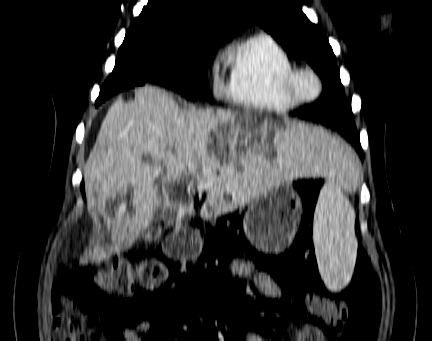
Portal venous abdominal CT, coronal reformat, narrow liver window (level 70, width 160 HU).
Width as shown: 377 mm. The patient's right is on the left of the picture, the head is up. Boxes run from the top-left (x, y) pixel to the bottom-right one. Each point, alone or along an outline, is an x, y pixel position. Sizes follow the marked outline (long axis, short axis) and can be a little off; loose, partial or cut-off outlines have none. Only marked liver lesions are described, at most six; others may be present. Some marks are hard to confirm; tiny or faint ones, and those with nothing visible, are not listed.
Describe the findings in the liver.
There are at least eight marked areas on this plane; they are parts of at least four liver lesions. (1a) Lobulated hypoattenuating, poorly enhancing part, 74 x 55 mm overall, in the left lobe, outline 234,106 252,106 260,112 283,117 285,128 281,128 275,137 276,154 272,162 263,154 248,151 242,157 241,171 231,171 230,168 220,168 216,160 206,154 209,132 215,132 220,123 228,119. (1b) Lobulated hypoattenuating part in the liver, at (175, 193). (1c) Large hypoattenuating part, mainly in the right lobe, at (121, 207). (2) 13 x 11 mm hypoattenuating focal lesion in the liver, outline 126,89 131,89 131,91 134,92 133,99 131,99 130,102 124,102 124,100 122,99 122,94 123,92 126,91. (1d) 11 x 9 mm round hypoattenuating, poorly enhancing part in the liver, outline 144,152 146,152 147,155 150,155 151,162 142,162 141,157 144,154. (3) Mildly hypoattenuating lesion in the left hepatic lobe, at (211, 209).
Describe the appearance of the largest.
Part 1a measures about 55 HU against about 90 HU in the liver around it. It could be a cluster of lesions or two adjacent lesions that have merged.